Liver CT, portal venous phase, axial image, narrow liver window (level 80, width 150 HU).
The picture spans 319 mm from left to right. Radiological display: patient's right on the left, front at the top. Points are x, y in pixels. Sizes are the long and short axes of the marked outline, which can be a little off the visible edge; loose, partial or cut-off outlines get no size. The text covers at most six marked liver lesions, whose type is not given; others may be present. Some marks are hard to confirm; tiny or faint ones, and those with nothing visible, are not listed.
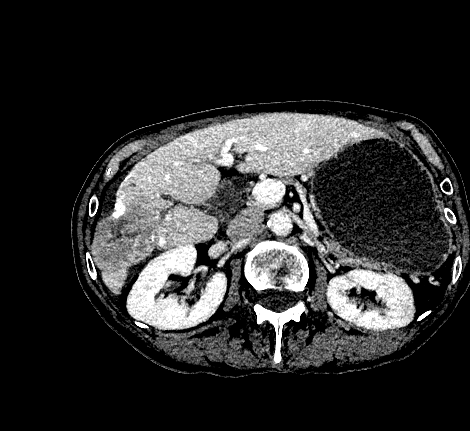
Hypoattenuating lesion in the right lobe, about 50 x 36 mm. It is hypoattenuating to the liver parenchyma by about 30 HU (80 versus 110 HU).